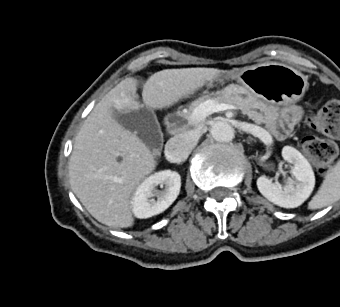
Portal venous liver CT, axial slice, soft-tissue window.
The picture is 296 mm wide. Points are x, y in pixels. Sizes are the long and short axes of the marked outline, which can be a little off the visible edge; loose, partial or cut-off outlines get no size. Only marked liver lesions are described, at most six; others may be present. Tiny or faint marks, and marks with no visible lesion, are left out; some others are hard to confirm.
FINDINGS: Hypoattenuating focal lesion in the right hepatic lobe, about 0.5 cm. It is too small to characterize. It lies at (119, 159).
Conclusion: Hypoattenuating focal lesion in the right hepatic lobe, up to 5 mm here.